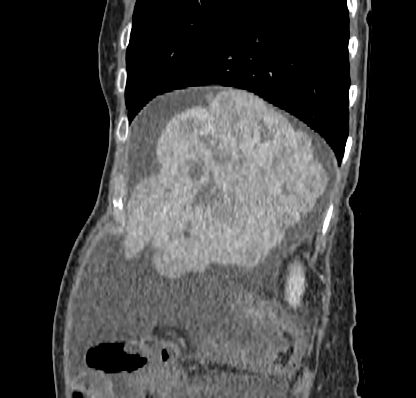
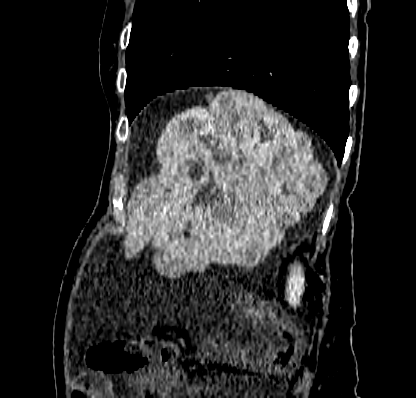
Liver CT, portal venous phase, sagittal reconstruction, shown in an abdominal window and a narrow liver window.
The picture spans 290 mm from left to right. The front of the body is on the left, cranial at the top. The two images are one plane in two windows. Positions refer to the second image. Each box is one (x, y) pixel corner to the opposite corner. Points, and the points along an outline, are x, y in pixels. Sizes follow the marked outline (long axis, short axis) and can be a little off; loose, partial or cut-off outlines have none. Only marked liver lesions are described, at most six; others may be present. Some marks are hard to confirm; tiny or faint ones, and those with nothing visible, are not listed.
{"findings": "This plane shows at least four marked areas, which belong to at least three liver lesions. (1a) Large hypoattenuating part in the right liver lobe, at (201, 139). (2) Hypoattenuating lesion in the right liver lobe, at (253, 255). (1b) Hypoattenuating part, 7 mm, in the right lobe, outline 184,229 189,229 189,237 184,237 182,234. (3) Hypoattenuating focal lesion, in the right liver lobe, posteriorly, at (286, 191). This plane passes near its edge.", "appearance": "Part 1a's attenuation is about 85 HU; the adjacent liver is about 105 HU. It enhances unevenly, from about 40 to 125 HU. It may consist of adjoining lesions.", "impression": "Multiple liver lesions in the right lobe. All are hypoattenuating to the liver."}